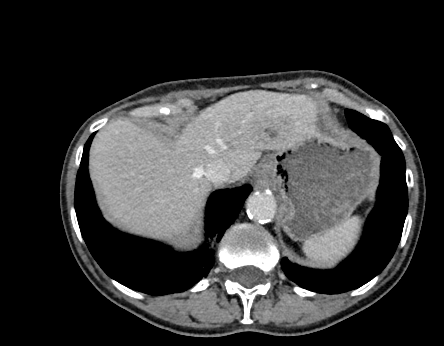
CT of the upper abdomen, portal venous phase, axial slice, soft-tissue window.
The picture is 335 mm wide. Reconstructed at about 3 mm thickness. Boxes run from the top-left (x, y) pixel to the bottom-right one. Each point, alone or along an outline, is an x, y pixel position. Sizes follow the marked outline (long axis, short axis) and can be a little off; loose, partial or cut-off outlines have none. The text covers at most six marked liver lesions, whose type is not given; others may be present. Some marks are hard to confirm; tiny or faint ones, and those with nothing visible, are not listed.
Description: This slice shows a hypoattenuating focal lesion in the left liver lobe. It is hypoattenuating to the liver parenchyma by about 20 HU (95 versus 115 HU). Position: (280, 129).
IMPRESSION: Hypoattenuating focal lesion in the left liver lobe on this slice.